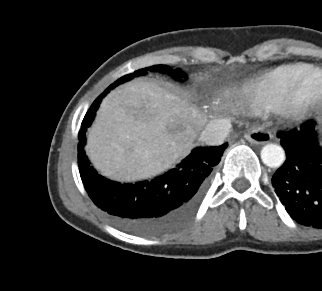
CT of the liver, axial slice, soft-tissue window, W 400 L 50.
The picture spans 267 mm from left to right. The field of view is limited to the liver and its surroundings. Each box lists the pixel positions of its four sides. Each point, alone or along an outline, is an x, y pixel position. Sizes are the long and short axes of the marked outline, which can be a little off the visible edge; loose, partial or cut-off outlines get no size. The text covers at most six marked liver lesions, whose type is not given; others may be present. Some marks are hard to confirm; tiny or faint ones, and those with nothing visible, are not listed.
This slice shows two marked liver lesions. (1) Hypoattenuating mass, mainly in the right lobe, at (182, 128). (2) Hypoattenuating lesion in the right liver lobe, toward the front, at (142, 111). Lesion 1 is hypoattenuating to the liver parenchyma by about 20 HU (85 versus 105 HU).